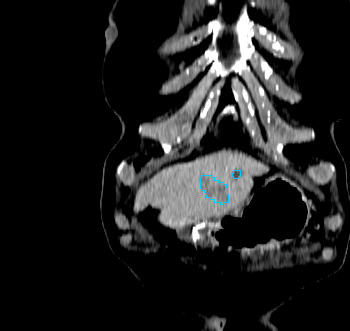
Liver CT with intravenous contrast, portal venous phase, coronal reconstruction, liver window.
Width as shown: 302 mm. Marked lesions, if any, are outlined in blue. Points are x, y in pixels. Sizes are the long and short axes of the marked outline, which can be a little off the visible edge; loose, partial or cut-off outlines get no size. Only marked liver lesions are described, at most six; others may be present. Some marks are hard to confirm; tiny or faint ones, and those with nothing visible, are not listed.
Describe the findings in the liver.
Two focal liver lesions are marked on this plane. (1) Ovoid hypoattenuating mass lesion, 3.0 x 1.7 cm, in the left hepatic lobe, at (214, 190). (2) Hypoattenuating lesion, 0.7 cm, in the left lobe, at (236, 174). Lesion 2 is too small to characterize.
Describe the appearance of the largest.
Lesion 1 is hypoattenuating to the liver parenchyma by about 20 HU (105 versus 125 HU).